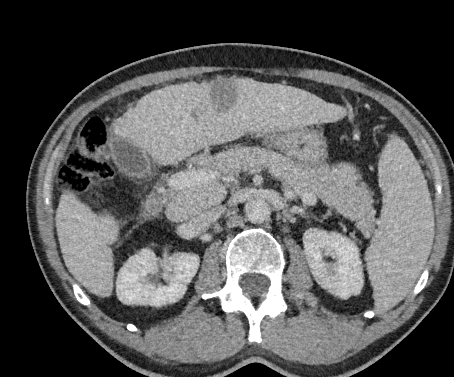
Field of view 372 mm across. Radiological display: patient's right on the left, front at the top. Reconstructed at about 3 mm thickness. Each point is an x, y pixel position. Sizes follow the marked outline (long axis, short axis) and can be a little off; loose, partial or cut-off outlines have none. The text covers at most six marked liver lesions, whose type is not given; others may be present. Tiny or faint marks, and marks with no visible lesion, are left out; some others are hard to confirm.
Portal venous abdominal CT, axial image, soft-tissue window, W 400 L 40.
Description: One marked liver lesion appears as two separate parts on this slice. (1a) Poorly enhancing, hypoattenuating part in the left lobe, abutting the liver capsule, at (223, 93). This slice passes near its lower end. (1b) Hypoattenuating part, in the liver, at (195, 113). This slice passes near its lower end. Part 1a's attenuation is about 50 HU; the adjacent liver is about 105 HU. Its margin is well defined.